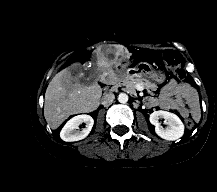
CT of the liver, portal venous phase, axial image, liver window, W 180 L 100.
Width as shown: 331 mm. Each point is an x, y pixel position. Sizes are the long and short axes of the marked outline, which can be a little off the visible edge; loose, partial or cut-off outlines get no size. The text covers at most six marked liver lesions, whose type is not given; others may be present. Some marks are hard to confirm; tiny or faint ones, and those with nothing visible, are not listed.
FINDINGS: Large hypoattenuating lesion in the liver. Its attenuation is about 75 HU; the adjacent liver is about 100 HU. Its outline is notched, as when neighboring lesions touch. It lies at (86, 75).
IMPRESSION: Large hypoattenuating lesion in the liver on this slice.